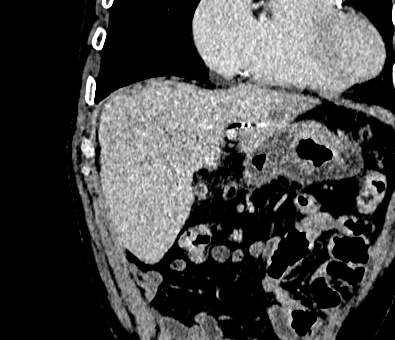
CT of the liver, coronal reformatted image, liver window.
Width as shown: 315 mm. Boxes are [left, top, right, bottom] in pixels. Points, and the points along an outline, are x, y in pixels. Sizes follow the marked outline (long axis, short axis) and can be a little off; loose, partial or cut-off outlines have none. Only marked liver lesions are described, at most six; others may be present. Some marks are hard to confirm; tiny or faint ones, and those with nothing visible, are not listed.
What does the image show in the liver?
There is a hypoattenuating focal lesion in the left hepatic lobe, measuring about 1.2 x 1.0 cm.
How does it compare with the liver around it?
It measures about 45 HU against about 75 HU in the liver around it.
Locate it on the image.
Outline: 276,108 281,109 284,114 281,119 272,119 269,117 270,110.